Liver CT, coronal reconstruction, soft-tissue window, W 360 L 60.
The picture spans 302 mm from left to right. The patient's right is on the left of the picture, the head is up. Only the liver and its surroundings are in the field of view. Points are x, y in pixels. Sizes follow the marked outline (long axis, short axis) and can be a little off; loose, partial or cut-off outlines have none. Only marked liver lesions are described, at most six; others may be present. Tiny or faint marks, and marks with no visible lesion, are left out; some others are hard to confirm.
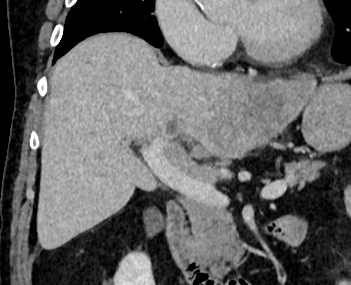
Two marked liver lesions are seen on this plane. (1) Oval hypoattenuating lesion, 9.6 x 6.4 cm, in the left liver lobe, at (246, 111). (2) Round hypoattenuating lesion, 1.7 x 1.4 cm, in the liver, at (173, 127). Lesion 1 measures about 75 HU against about 100 HU in the liver around it.